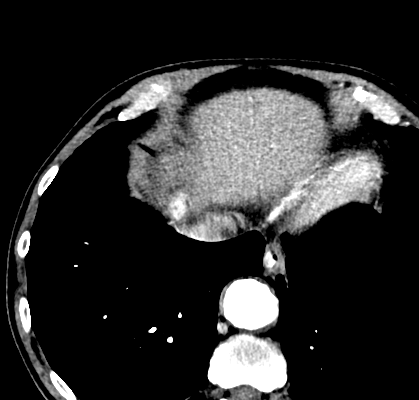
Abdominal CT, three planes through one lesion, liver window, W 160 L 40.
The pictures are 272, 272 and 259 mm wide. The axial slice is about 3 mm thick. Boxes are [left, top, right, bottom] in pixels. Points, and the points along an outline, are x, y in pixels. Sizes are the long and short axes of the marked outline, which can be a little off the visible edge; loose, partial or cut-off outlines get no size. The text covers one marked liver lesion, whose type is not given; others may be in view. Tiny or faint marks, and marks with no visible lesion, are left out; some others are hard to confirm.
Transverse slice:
Rounded hyperattenuating focal lesion in the liver, about 15 by 13 mm. It measures about 105 HU against about 45 HU in the liver around it. Its bounding box is [167, 198, 185, 219].
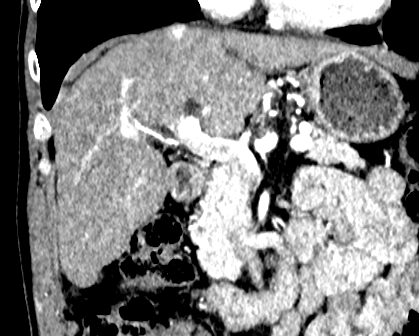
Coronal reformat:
11 by 8 mm. Its bounding box is [170, 25, 185, 36].
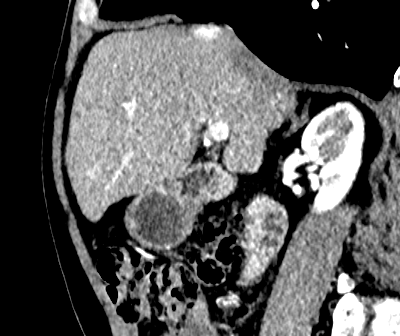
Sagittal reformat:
17 by 8 mm. It lies within [195, 25, 219, 36].
Summary: The lesion has a longest axial diameter of 16 mm over all slices, spans 8 mm from top to bottom and holds about 0.93 mL.